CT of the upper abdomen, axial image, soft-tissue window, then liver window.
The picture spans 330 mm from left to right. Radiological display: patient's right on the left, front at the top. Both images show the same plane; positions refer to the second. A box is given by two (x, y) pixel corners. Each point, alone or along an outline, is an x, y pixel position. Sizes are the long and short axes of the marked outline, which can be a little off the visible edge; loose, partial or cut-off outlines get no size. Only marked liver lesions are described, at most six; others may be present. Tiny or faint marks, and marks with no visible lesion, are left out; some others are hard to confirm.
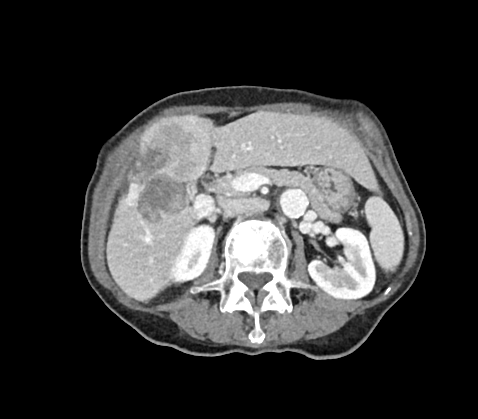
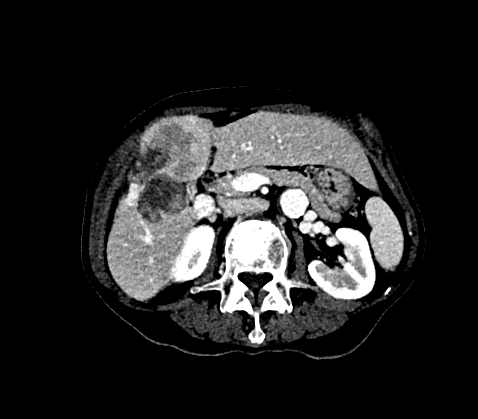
There is a hypoattenuating lesion mostly in the right hepatic lobe, measuring about 7.0 x 4.7 cm. Its attenuation is about 95 HU; the adjacent liver is about 145 HU. It is heterogeneous, ranging from about 50 to 140 HU. Location on the image: (128, 123)-(198, 221).